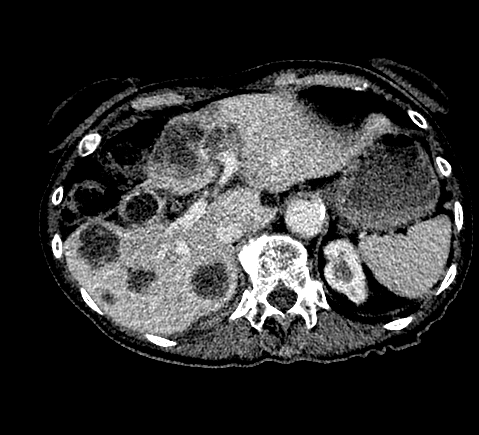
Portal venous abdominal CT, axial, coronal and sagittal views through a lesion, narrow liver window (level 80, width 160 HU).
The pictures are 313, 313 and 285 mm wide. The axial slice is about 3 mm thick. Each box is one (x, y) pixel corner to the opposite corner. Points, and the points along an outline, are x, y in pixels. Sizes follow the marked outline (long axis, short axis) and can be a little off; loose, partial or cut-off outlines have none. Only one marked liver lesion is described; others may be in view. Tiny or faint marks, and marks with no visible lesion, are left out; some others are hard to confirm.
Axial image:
A large hypoattenuating lesion is seen in the liver. Its attenuation is about 55 HU; the adjacent liver is about 100 HU. It is partially enhancing, ranging from about 25 to 100 HU. Position: (186, 147).
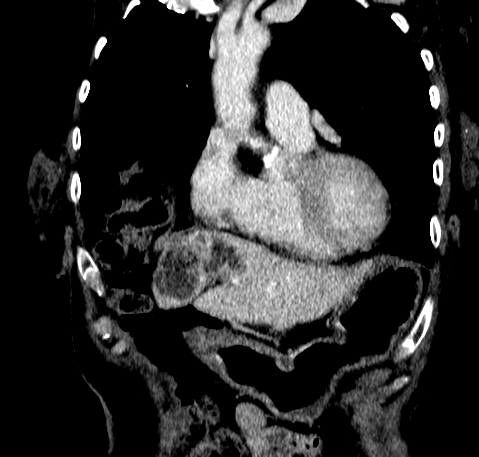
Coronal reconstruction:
6.1 x 4.1 cm. Outline: 198,234 205,234 209,237 223,238 230,245 234,246 237,253 240,255 244,266 243,270 230,279 223,280 222,282 203,282 194,294 185,300 169,299 168,297 160,296 156,291 154,278 161,258 174,238 192,238.
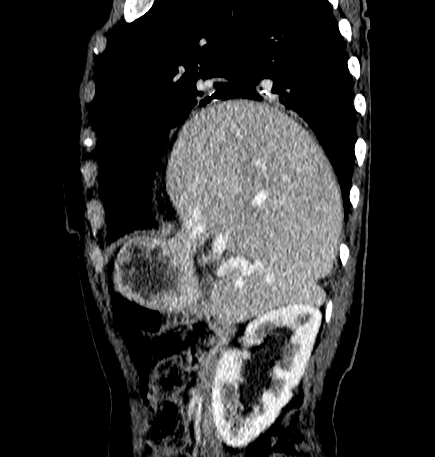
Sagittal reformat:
4.8 x 3.6 cm. Its edge follows 140,237 147,238 154,245 160,246 164,253 169,255 174,265 179,269 179,294 167,302 147,302 146,300 139,299 128,291 121,283 119,271 120,255 128,241.
Impression: Large hypoattenuating lesion in the liver.